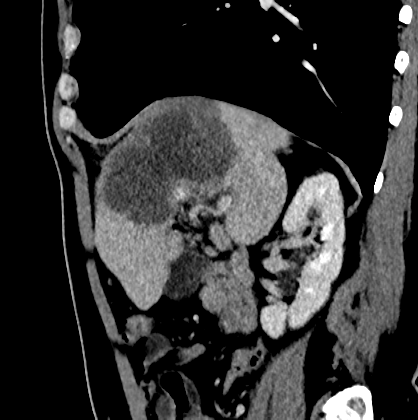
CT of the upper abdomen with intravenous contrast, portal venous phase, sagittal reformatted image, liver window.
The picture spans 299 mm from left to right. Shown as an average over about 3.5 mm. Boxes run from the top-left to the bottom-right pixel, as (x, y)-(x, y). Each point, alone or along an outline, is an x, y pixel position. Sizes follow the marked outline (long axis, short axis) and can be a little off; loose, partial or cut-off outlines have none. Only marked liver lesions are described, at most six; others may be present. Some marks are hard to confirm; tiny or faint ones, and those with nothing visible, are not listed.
{"findings": "Poorly enhancing, hypoattenuating lesion in the liver, subcapsular, about 10.7 x 7.4 cm.", "appearance": "It is hypoattenuating to the liver parenchyma by about 50 HU (40 versus 90 HU).", "position": "It lies within (103, 97)-(237, 224).", "impression": "Poorly enhancing, hypoattenuating lesion in the liver, up to 10.7 cm here."}